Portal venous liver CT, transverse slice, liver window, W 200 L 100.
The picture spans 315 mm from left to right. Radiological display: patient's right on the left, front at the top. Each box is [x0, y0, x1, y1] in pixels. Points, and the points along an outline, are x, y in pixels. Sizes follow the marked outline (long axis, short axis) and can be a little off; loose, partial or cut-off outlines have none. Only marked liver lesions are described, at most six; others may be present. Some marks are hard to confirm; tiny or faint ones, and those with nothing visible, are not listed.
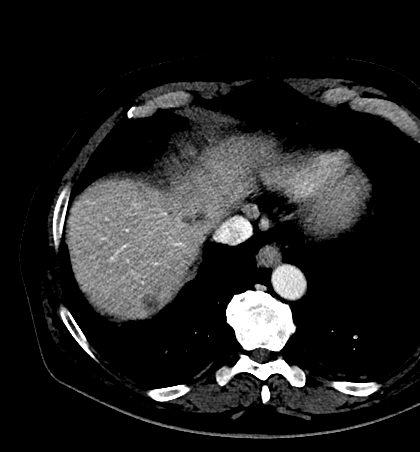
This slice shows at least two marked liver lesions. (1) 1.2 x 1.0 cm rounded hypoattenuating lesion in the right lobe, toward the back, outline 146,295 150,295 155,298 155,307 148,308 145,306 143,298. (2) 0.8 x 0.6 cm hypoattenuating lesion in the liver, outline 198,213 202,213 204,215 204,218 201,220 196,220 195,216. Lesion 2 is too small to characterize. Lesion 1 measures about 65 HU against about 100 HU in the liver around it.